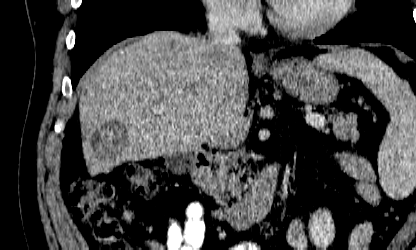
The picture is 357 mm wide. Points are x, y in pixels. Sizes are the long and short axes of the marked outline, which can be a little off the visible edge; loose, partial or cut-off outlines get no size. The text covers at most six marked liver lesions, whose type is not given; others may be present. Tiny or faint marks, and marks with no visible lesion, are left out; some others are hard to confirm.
Liver CT, coronal reformatted image, narrow liver window (level 60, width 200 HU).
On this image: Two marked liver lesions are seen on this plane. (1) Round hypoattenuating mass, 3.8 x 3.7 cm, in the right hepatic lobe, at (107, 141). (2) Ovoid hypoattenuating lesion, 1.0 x 0.6 cm, in the liver, at (172, 45). Lesion 1's attenuation is about 45 HU; the adjacent liver is about 75 HU.
Conclusion: Multiple liver lesions, up to 3.8 cm here.